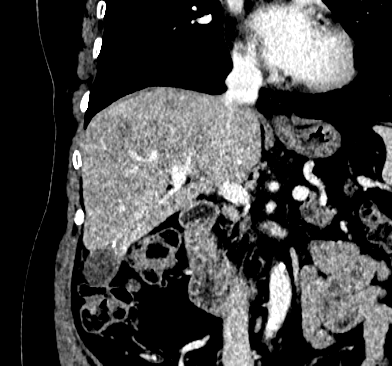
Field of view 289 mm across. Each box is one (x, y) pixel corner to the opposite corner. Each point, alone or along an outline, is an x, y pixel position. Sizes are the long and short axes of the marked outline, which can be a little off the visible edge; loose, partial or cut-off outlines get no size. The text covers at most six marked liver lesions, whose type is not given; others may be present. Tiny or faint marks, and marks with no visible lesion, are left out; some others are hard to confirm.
CT abdomen, portal venous phase, coronal reformatted image, liver window, W 180 L 70.
This plane shows at least two marked liver lesions. (1) 3.1 x 2.4 cm hypoattenuating, poorly enhancing mass in the right liver lobe, within (83, 248) to (118, 285). (2) 1.3 x 1.1 cm rounded hypoattenuating lesion in the right hepatic lobe, within (117, 121) to (131, 137). Lesion 1 is hypoattenuating to the liver parenchyma by about 55 HU (35 versus 90 HU).